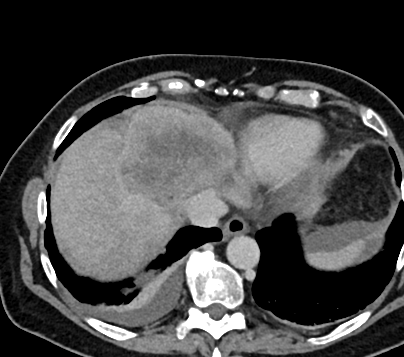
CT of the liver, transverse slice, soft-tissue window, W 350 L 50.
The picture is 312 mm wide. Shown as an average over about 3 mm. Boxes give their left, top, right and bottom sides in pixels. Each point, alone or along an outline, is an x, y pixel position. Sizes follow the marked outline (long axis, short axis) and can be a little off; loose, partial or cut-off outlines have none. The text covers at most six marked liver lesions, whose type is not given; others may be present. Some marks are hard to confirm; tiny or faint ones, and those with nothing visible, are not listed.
{"findings": "This slice shows a large hypoattenuating lesion in the liver.", "appearance": "Its attenuation is about 55 HU; the adjacent liver is about 85 HU.", "position": "(169, 156).", "impression": "Large hypoattenuating lesion in the liver on this slice."}